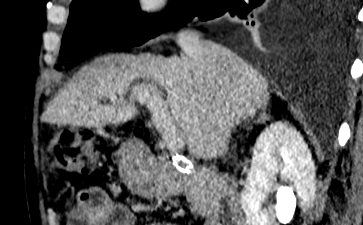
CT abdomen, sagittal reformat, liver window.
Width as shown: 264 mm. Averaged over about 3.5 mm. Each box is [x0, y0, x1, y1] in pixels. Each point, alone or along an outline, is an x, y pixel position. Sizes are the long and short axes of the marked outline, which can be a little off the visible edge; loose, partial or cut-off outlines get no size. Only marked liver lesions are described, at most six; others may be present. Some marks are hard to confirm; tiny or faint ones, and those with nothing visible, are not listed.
Findings: A hypoattenuating lesion is seen in the liver; it measures about 8 by 5 mm on this plane. At this size it is too small to characterize. Outline: 100,99 108,99 109,102 103,105 99,102.
Impression: Hypoattenuating lesion in the liver, 8 mm on this plane.